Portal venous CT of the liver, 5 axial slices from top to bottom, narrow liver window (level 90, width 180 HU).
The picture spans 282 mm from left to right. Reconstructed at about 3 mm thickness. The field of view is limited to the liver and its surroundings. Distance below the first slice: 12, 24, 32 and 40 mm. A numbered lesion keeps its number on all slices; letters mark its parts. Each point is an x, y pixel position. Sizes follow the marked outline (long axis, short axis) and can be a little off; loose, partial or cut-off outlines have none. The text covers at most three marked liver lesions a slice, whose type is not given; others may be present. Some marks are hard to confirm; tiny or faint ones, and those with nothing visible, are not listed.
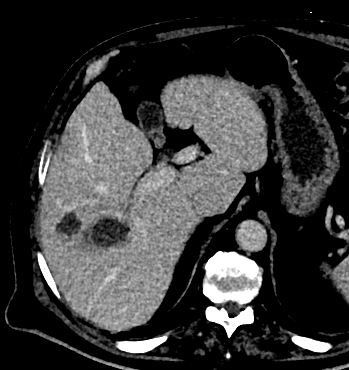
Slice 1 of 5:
(1) Large hypoattenuating lesion in the right liver lobe. It is hypoattenuating to the liver parenchyma by about 65 HU (35 versus 100 HU). It is partially enhancing, ranging from about 15 to 80 HU. It lies at (102, 233).
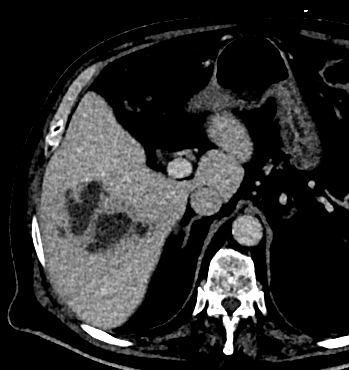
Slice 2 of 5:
(1) A hypoattenuating lesion is seen in the right lobe; it measures about 7.6 x 5.9 cm overall on this slice. Its attenuation is about 40 HU; the adjacent liver is about 95 HU. It enhances only in part, measuring from about 20 to 85 HU.
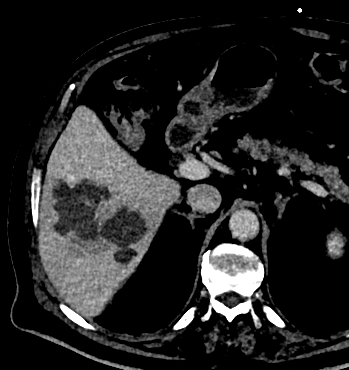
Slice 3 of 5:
(1) Large lobulated hypoattenuating lesion in the right lobe. Its attenuation is about 35 HU; the adjacent liver is about 95 HU. It enhances only in part, measuring from about 20 to 80 HU. It lies at (91, 227).
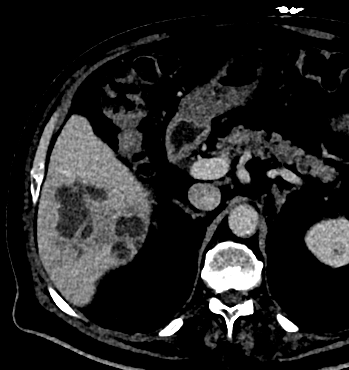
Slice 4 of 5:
(1) This slice shows a large hypoattenuating lesion in the right liver lobe. It measures about 50 HU against about 95 HU in the liver around it. It enhances only in part, measuring from about 25 to 85 HU. Location on the image: (84, 223).
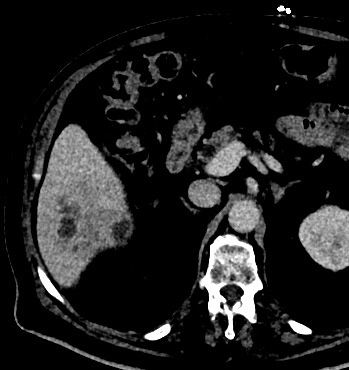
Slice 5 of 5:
(1) This slice shows a large lobulated hypoattenuating mass in the right liver lobe. Its attenuation is about 70 HU; the adjacent liver is about 95 HU. It is partially enhancing, ranging from about 25 to 90 HU. Position: (81, 228).
Summary: One liver lesion is marked in the scan in the right lobe.